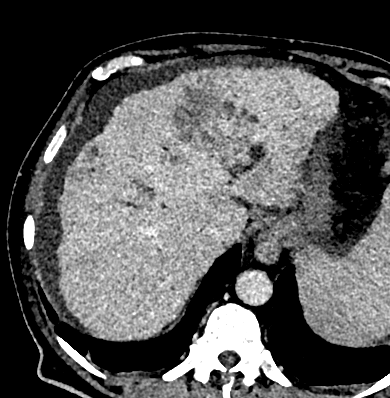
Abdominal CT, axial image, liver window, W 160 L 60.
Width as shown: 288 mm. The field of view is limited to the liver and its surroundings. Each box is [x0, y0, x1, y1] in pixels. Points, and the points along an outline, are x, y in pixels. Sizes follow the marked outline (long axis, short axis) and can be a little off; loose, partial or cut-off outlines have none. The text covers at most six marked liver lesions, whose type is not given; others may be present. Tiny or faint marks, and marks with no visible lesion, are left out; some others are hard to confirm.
Four marked liver lesions are seen on this slice. (1) Large hypoattenuating lesion in the left lobe, at (205, 117). (2) Mildly hypoattenuating mass lesion, in the right lobe, at (93, 166). (3) 1.5 x 1.3 cm round hypoattenuating focal lesion in the left hepatic lobe, outline 255,144 261,144 265,150 264,157 258,162 252,162 248,154 250,147. (4) Hypoattenuating lesion, 0.6 x 0.4 cm, in the liver, within [171, 156, 177, 161]. Lesion 4 is too small to characterize. Lesion 1's attenuation is about 60 HU; the adjacent liver is about 85 HU. It is heterogeneous, ranging from about 35 to 95 HU.